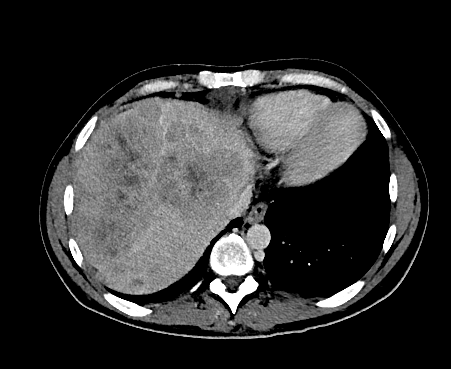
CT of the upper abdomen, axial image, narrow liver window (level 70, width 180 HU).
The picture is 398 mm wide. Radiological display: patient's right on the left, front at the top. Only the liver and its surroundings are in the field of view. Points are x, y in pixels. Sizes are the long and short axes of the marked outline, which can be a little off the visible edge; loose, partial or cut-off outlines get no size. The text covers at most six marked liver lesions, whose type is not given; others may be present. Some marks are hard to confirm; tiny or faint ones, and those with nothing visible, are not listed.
Description: There are three marked areas on this slice; they are parts of two liver lesions. (1a) Faintly hypoattenuating part in the liver, 16.1 x 11.3 cm overall, at (120, 174). (1b) 2.8 x 1.7 cm faintly hypoattenuating part in the liver, at (176, 132). (2) Hypoattenuating lesion, 0.7 cm, in the right liver lobe, posteriorly, at (137, 282). Part 1a is hypoattenuating to the liver parenchyma by about 10 HU (70 versus 80 HU). It may consist of adjoining lesions.
Impression: Multiple liver lesions in both lobes, up to 16.1 cm here. All are hypoattenuating to the liver.